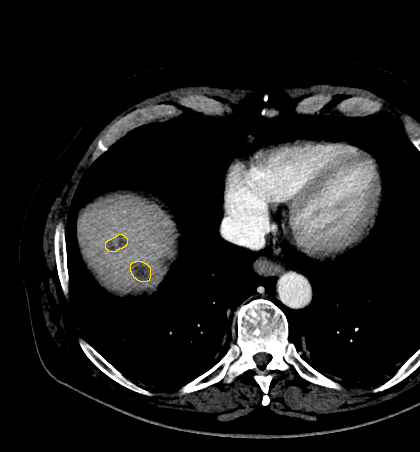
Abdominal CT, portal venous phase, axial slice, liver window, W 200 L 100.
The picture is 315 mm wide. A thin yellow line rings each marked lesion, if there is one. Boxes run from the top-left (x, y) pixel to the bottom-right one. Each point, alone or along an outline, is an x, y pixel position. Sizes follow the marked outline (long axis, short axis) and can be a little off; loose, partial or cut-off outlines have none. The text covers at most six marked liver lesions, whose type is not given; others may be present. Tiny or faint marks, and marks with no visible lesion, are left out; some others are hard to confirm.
- Findings: Two marked liver lesions are seen on this slice. (1) Hypoattenuating, poorly enhancing focal lesion, 17 by 12 mm, in the right hepatic lobe, at (141, 271). (2) Oval hypoattenuating lesion, 16 by 9 mm, in the right liver lobe, at (120, 241).
- Appearance: Lesion 1's attenuation is about 55 HU; the adjacent liver is about 100 HU.
- Impression: Multiple liver lesions in the right lobe, up to 1.7 cm here.